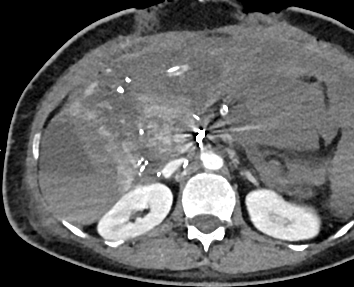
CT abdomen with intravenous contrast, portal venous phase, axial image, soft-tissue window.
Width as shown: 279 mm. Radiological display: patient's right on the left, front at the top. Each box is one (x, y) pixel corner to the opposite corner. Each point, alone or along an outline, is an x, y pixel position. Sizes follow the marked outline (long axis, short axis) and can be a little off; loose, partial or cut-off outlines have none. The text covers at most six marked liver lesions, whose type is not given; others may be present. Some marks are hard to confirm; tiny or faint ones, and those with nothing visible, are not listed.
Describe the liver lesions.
There is a large mass in the right lobe.
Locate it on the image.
Position: (83, 174).